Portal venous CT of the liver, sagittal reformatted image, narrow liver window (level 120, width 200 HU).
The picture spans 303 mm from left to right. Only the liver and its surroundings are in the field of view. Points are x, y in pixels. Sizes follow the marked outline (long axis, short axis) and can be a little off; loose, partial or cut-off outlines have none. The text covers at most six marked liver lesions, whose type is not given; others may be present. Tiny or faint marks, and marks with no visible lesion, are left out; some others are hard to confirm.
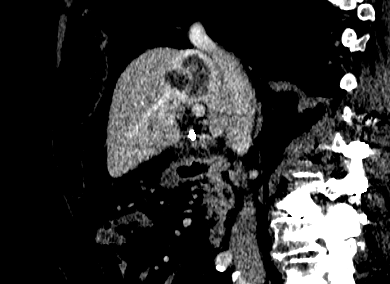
{"findings": "This plane shows a hypoattenuating lesion in the liver. Only its margin lies in this plane.", "appearance": "Its attenuation is about 70 HU; the adjacent liver is about 135 HU. It is partially enhancing, ranging from about 35 to 125 HU. It could be a cluster of lesions or two adjacent lesions that have merged. Its margin is well defined.", "position": "It lies at (193, 77).", "impression": "Hypoattenuating lesion in the liver on this plane."}